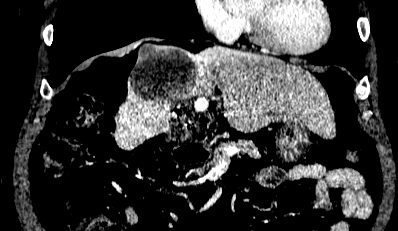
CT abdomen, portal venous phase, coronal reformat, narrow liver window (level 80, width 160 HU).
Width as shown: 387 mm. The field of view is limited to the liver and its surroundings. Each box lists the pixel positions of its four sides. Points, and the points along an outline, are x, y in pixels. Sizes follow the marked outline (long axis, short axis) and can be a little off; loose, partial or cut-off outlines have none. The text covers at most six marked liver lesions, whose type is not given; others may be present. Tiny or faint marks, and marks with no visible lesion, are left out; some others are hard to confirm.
A hypoattenuating mass lesion is seen in the liver, subcapsular; it measures about 67 x 57 mm on this plane. It measures about 35 HU against about 115 HU in the liver around it. It enhances only in part, measuring from about 5 to 70 HU. Position: left=130, top=45, right=196, bottom=101.